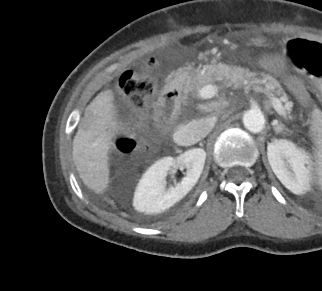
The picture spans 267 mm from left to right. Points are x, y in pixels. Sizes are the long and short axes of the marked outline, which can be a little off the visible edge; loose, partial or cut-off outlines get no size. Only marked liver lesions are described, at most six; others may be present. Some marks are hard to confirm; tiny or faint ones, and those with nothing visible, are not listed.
CT of the liver, axial slice, soft-tissue window, W 400 L 50.
FINDINGS: Hypoattenuating focal lesion in the right liver lobe. It is larger on the slices above. It is hypoattenuating to the liver parenchyma by about 20 HU (85 versus 105 HU). Position: (86, 125).
Impression: Hypoattenuating focal lesion in the right liver lobe on this slice.